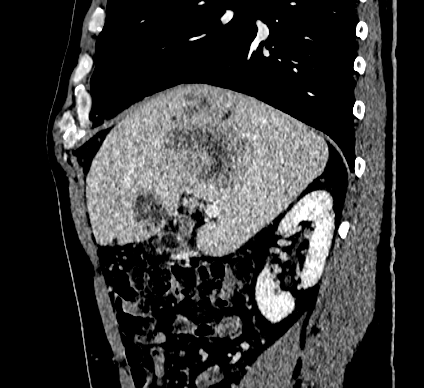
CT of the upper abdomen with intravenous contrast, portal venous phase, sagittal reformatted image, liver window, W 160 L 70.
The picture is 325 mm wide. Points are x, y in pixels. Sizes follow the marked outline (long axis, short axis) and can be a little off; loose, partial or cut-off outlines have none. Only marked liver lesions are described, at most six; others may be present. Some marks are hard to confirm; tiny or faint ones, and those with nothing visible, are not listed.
{"findings": "This plane shows at least three marked areas that join into one lesion outside it. (1a) Large hypoattenuating part, in the liver, at (211, 151). (1b) Poorly enhancing, hypoattenuating part, 30 x 23 mm, in the liver, at (149, 212). (1c) Hypoattenuating part in the liver, at (199, 102).", "appearance": "Part 1a's attenuation is about 65 HU; the adjacent liver is about 90 HU."}